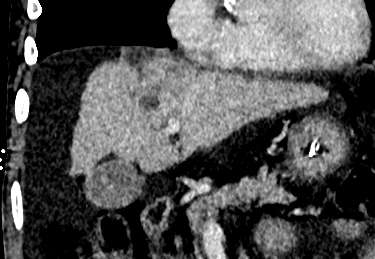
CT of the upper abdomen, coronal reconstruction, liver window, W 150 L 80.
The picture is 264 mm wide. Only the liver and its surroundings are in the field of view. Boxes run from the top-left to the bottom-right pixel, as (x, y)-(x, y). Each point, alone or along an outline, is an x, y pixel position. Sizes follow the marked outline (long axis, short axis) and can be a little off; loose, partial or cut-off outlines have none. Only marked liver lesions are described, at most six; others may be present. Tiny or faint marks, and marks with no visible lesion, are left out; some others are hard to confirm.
Description: One marked liver lesion appears as two separate parts on this plane. (1a) Hypoattenuating part, in the liver, subcapsular, at (138, 58). (1b) Hypoattenuating part, in the liver, at (173, 68). Part 1a is hypoattenuating to the liver parenchyma by about 30 HU (60 versus 90 HU). It is heterogeneous, ranging from about 35 to 90 HU. It could be a cluster of lesions or two adjacent lesions that have merged.